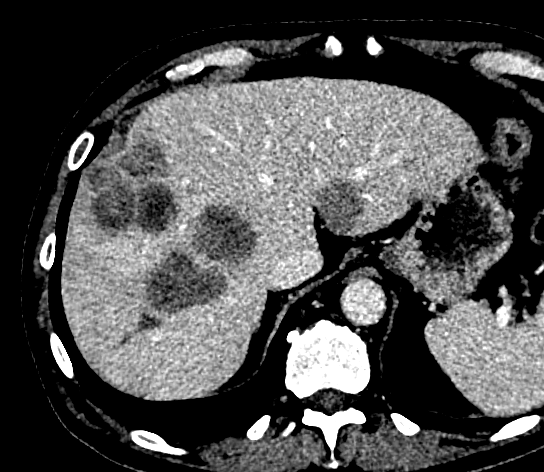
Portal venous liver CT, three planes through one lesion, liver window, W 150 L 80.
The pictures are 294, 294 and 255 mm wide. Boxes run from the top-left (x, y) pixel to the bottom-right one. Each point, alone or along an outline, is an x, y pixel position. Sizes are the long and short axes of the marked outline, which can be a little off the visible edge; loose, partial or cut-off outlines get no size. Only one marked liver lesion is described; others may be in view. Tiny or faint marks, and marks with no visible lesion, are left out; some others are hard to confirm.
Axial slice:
This slice shows a round hypoattenuating mass lesion mostly in the left hepatic lobe, subcapsular, about 30 by 26 mm. Its attenuation is about 60 HU; the adjacent liver is about 100 HU. Its edge follows 335,180 350,182 358,190 364,202 363,212 356,226 351,231 345,233 335,232 327,228 316,209 319,192.
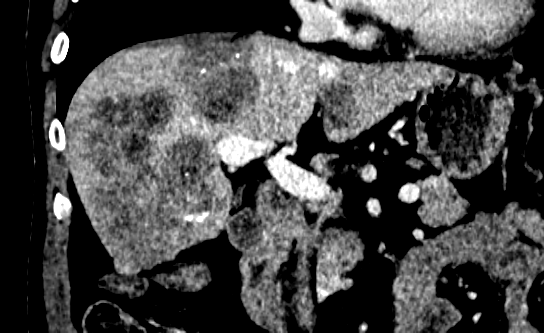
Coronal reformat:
28 by 23 mm. Its edge follows 330,83 342,83 350,87 354,92 360,107 360,119 356,127 349,128 348,130 330,130 326,127 321,115 320,94 323,87.
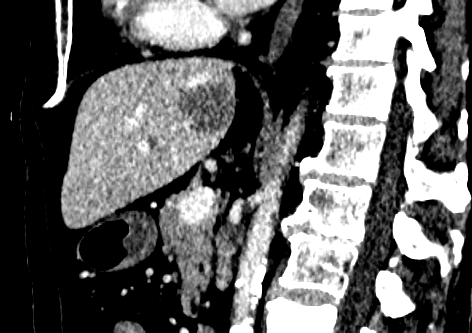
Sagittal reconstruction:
30 by 29 mm. Outline: 202,83 221,83 228,89 233,100 232,114 228,123 217,132 210,132 209,134 194,130 189,120 180,110 180,102 184,92.
Impression: The lesion spans 27 mm transverse, 29 mm anteroposterior and 28 mm craniocaudal, volume about 11 mL.